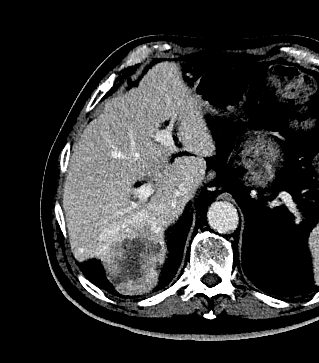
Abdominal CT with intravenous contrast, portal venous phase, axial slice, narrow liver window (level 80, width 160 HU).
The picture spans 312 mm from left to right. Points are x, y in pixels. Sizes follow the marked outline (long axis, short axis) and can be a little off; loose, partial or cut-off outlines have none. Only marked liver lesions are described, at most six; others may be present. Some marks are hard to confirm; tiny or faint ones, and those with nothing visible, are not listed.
There is a hypoattenuating mass lesion in the right lobe, measuring about 7.4 x 5.7 cm. It is hypoattenuating to the liver parenchyma by about 35 HU (75 versus 110 HU). It shows heterogeneous contrast enhancement, from about 40 to 110 HU.